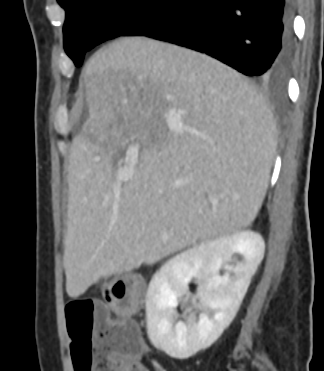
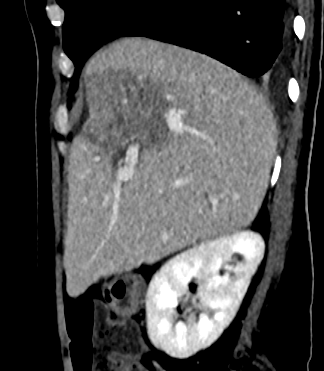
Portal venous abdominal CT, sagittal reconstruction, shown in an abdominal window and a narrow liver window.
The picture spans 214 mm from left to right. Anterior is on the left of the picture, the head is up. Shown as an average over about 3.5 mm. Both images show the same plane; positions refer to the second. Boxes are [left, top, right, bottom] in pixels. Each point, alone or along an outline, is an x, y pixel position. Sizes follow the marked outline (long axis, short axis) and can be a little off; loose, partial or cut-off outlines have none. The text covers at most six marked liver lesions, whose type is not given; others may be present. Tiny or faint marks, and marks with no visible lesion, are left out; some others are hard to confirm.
Description: Hypoattenuating lesion mostly in the right hepatic lobe, about 66 by 59 mm. Its attenuation is about 75 HU; the adjacent liver is about 100 HU. Its edge follows 107,68 129,68 161,83 164,94 170,103 165,115 168,127 168,138 165,143 154,147 143,147 138,143 130,143 126,145 120,154 111,154 83,137 83,130 93,117 87,93 88,79.
Summary: Hypoattenuating lesion mostly in the right hepatic lobe, 6.6 cm on this plane.